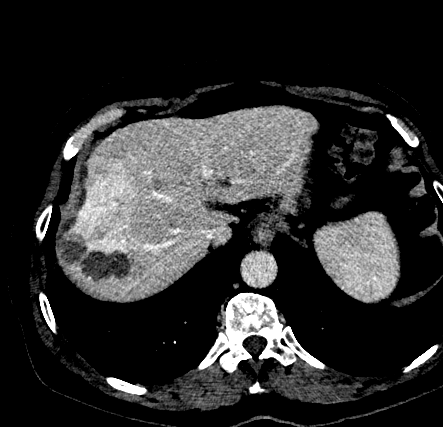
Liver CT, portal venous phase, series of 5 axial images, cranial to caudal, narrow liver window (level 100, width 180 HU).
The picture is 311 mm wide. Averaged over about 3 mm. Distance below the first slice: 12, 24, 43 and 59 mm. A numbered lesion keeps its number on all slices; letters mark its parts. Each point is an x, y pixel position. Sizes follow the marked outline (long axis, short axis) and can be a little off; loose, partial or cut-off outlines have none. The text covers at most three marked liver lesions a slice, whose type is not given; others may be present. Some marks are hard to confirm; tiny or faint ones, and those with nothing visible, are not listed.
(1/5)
(1) There is a poorly enhancing, hypoattenuating lesion in the right lobe, measuring about 54 by 21 mm overall. Its attenuation is about 55 HU; the adjacent liver is about 120 HU. It may consist of adjoining lesions.
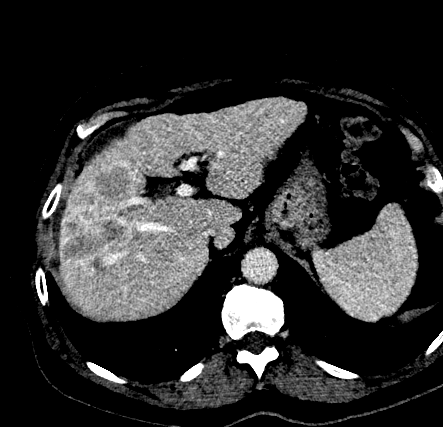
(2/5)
This slice shows four marked areas, which belong to three liver lesions. (2) Round hypoattenuating lesion, 25 by 23 mm, in the right liver lobe, at (114, 184). (3) Rounded hypoattenuating focal lesion, 16 by 14 mm, in the right lobe, at (111, 230). (1a) Hypoattenuating part in the right lobe, at (72, 249). This slice passes near its lower end. Lesion 2 is hypoattenuating to the liver parenchyma by about 25 HU (100 versus 125 HU).
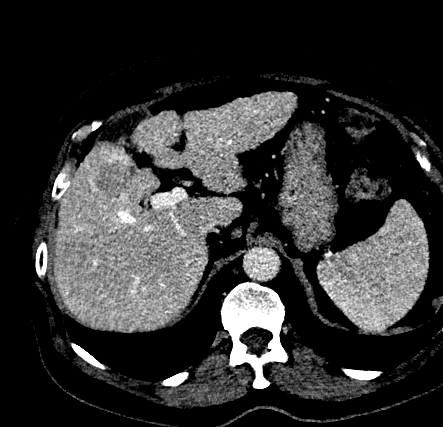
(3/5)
(2) There is a hypoattenuating focal lesion in the right liver lobe, measuring about 27 by 22 mm. It measures about 100 HU against about 120 HU in the liver around it.
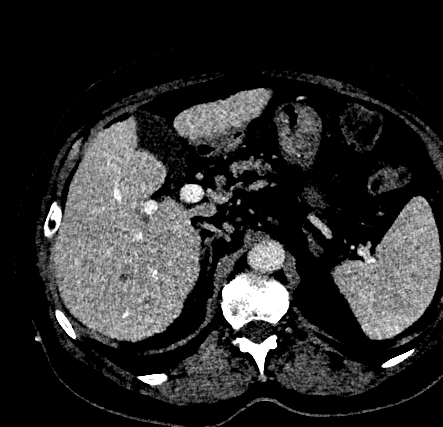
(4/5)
(4) This slice shows a hypoattenuating lesion in the right lobe, toward the back. Its attenuation is about 90 HU; the adjacent liver is about 110 HU. Location on the image: (126, 272).
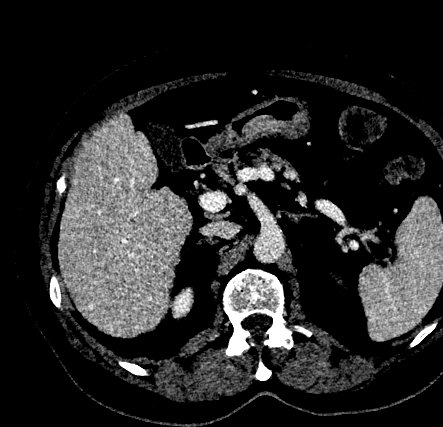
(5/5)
No focal liver lesion is marked on this slice.
IMPRESSION: These slices show four marked liver lesions in the right lobe.